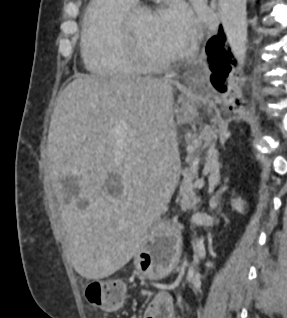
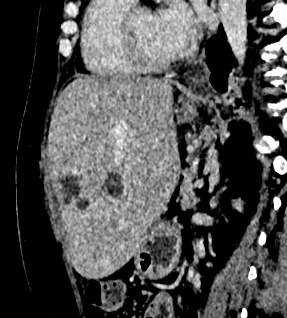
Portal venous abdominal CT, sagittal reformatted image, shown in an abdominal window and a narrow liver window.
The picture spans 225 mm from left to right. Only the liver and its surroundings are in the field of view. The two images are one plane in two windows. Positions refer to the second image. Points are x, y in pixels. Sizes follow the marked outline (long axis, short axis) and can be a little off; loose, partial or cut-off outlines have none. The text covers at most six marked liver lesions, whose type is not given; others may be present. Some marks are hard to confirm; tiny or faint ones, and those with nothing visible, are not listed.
This plane shows three marked areas, which belong to two liver lesions. (1a) Hypoattenuating part, in the liver, at (67, 188). (2) 20 x 16 mm hypoattenuating, poorly enhancing lesion in the liver, at (112, 186). (1b) Rounded hypoattenuating part, 10 x 8 mm, in the liver, at (81, 203). Part 1a measures about 35 HU against about 80 HU in the liver around it. It is partially enhancing, ranging from about 20 to 75 HU.